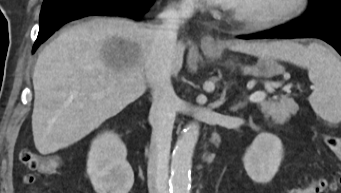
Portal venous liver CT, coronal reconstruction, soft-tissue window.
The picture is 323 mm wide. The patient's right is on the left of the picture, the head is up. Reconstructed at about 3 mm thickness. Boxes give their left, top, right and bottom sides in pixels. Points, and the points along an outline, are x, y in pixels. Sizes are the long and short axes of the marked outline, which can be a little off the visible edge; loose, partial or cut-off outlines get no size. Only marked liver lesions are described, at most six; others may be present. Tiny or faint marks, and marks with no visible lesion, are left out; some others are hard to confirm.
FINDINGS: This plane shows a poorly enhancing, hypoattenuating mass mostly in the right hepatic lobe. This plane passes near its edge. It measures about 35 HU against about 90 HU in the liver around it. Location on the image: (118, 54).
Summary: Poorly enhancing, hypoattenuating mass mostly in the right hepatic lobe on this plane.